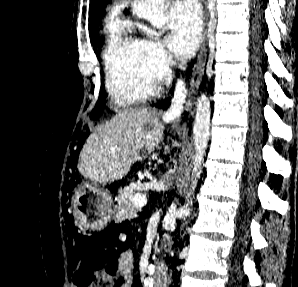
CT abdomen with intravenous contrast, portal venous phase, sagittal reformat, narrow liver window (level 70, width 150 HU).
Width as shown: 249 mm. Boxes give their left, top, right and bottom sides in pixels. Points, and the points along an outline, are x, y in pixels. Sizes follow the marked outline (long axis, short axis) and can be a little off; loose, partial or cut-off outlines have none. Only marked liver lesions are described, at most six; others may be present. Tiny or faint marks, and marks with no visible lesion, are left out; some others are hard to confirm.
- Findings: This plane shows two marked liver lesions. (1) 1.0 x 0.8 cm round hypoattenuating lesion in the liver, outline (147, 121) (153, 122) (153, 127) (151, 130) (148, 131) (145, 130) (144, 128) (144, 124). (2) 0.9 cm hypoattenuating lesion in the liver, outline (141, 147) (145, 147) (147, 150) (146, 155) (142, 156) (139, 155) (138, 150). Lesion 2 is too small to characterize.
- Appearance: Lesion 1's attenuation is about 60 HU; the adjacent liver is about 90 HU.
- Impression: Two liver lesions, the largest 1.0 cm on this plane.